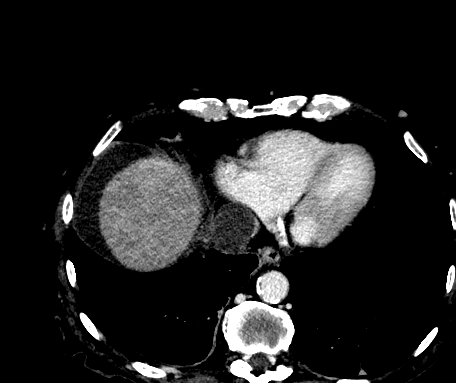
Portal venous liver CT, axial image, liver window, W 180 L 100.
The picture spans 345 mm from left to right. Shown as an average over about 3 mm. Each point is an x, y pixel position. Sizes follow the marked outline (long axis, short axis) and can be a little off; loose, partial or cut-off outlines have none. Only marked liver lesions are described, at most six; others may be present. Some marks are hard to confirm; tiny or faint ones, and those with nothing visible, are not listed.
FINDINGS: A round hypoattenuating, poorly enhancing lesion is seen in the liver. This slice passes near its upper end. It is hypoattenuating to the liver parenchyma by about 60 HU (40 versus 100 HU). Position: (231, 227).
Conclusion: Round hypoattenuating, poorly enhancing lesion in the liver.